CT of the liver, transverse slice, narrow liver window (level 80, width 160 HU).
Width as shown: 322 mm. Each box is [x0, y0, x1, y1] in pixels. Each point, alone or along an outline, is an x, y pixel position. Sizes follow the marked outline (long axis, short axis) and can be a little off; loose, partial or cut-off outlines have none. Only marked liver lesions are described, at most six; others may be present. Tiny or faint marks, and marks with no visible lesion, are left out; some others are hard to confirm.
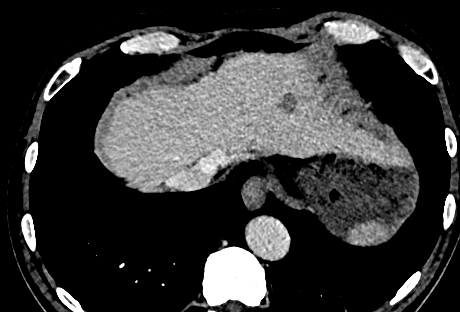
- Findings: This slice shows a hypoattenuating focal lesion in the left lobe, about 14 x 12 mm.
- Appearance: It is hypoattenuating to the liver parenchyma by about 35 HU (65 versus 100 HU).
- Position: Its outline runs through 285,94 290,94 295,100 294,108 290,112 285,112 279,106.
- Impression: Hypoattenuating focal lesion in the left lobe, up to 1.4 cm here.